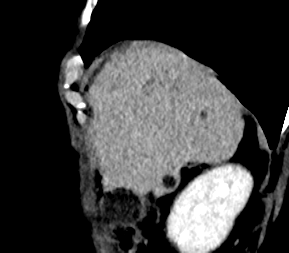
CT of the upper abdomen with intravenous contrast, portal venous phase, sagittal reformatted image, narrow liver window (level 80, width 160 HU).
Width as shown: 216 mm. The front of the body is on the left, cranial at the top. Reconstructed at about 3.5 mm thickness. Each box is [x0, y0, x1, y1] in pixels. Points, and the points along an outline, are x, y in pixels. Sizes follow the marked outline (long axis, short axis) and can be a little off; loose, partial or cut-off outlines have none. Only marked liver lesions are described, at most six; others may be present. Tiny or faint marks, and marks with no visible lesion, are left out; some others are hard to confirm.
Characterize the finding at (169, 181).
Rounded hypoattenuating lesion in the right hepatic lobe, about 10 x 10 mm. It is hypoattenuating to the liver parenchyma by about 85 HU (10 versus 95 HU). It is well defined.
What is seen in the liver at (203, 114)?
Hypoattenuating lesion in the right lobe, posteriorly, about 4 mm. It is too small to characterize.